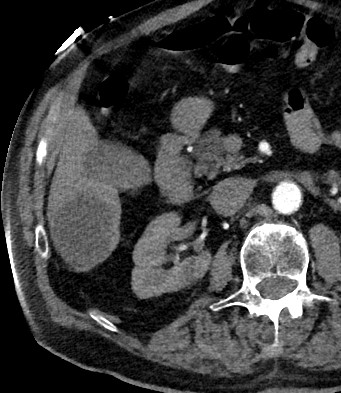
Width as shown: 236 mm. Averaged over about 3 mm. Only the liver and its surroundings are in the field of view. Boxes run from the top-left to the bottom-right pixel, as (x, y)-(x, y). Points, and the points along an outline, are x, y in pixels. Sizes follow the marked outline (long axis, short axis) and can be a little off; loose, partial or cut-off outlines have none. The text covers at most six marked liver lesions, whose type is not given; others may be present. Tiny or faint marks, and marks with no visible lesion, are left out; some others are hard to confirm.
CT of the upper abdomen, axial image, soft-tissue window.
{"findings": "There is a round hypoattenuating lesion in the right liver lobe, subcapsular, measuring about 5.0 x 4.4 cm.", "appearance": "It measures about 15 HU against about 50 HU in the liver around it.", "position": "(77, 193) (91, 193) (101, 196) (108, 201) (115, 213) (115, 226) (110, 239) (97, 253) (84, 262) (72, 262) (64, 257) (59, 251) (51, 231) (51, 221) (55, 210).", "impression": "Round hypoattenuating lesion, 5.0 cm, in the right liver lobe."}